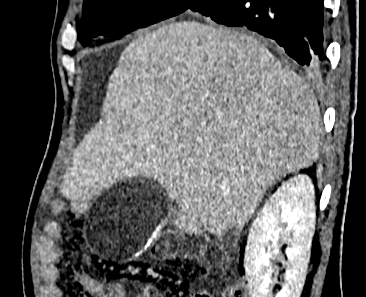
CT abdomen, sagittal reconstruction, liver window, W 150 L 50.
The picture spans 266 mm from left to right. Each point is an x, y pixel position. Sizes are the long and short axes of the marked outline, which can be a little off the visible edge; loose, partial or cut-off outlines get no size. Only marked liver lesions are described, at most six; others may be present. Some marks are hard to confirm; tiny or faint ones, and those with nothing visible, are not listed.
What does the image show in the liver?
There is a hypoattenuating focal lesion in the right hepatic lobe.
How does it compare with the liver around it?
Its attenuation is about 25 HU; the adjacent liver is about 70 HU.
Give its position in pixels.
Position: (230, 235).